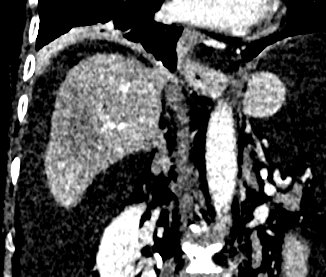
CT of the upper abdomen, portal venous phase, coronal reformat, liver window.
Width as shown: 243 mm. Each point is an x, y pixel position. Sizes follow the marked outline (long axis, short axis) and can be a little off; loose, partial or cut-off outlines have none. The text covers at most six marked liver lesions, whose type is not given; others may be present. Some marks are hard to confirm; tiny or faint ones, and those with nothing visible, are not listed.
FINDINGS: This plane shows a slightly hypoattenuating focal lesion in the right lobe. Its attenuation is about 95 HU; the adjacent liver is about 105 HU. Position: (73, 138).
Summary: Slightly hypoattenuating focal lesion in the right lobe.